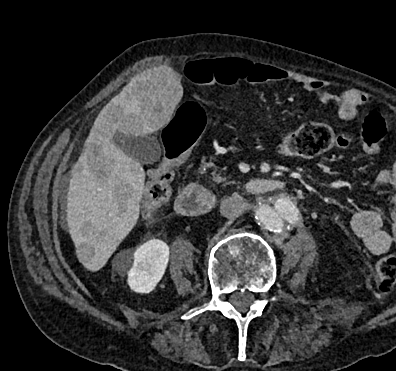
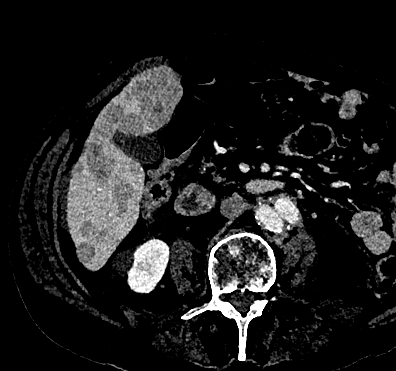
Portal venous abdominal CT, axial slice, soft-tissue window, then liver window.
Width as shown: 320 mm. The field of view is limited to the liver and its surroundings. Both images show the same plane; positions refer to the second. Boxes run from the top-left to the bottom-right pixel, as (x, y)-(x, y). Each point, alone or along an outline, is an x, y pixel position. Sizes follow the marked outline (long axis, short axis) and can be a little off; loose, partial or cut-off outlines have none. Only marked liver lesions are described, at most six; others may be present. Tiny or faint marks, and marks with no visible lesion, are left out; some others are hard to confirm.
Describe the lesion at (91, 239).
Hypoattenuating lesion in the right lobe, subcapsular. This slice passes near its lower end. Its attenuation is about 80 HU; the adjacent liver is about 100 HU.
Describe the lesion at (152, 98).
Large hypoattenuating mass mainly in the right lobe. It is larger on the slices above. It is hypoattenuating to the liver parenchyma by about 25 HU (70 versus 95 HU). It may consist of adjoining lesions.